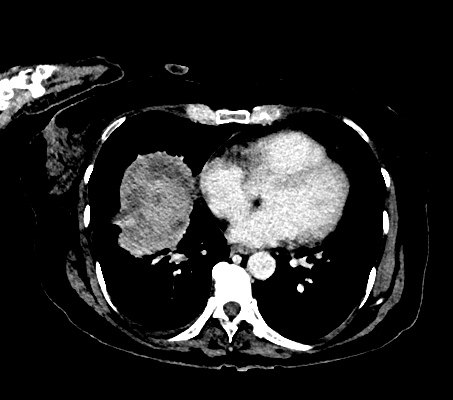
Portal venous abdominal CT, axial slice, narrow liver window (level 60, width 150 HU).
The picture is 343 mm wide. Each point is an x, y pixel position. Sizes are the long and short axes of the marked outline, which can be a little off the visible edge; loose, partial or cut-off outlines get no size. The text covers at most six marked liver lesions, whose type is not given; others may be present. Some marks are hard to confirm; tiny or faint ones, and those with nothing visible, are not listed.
- Findings: One marked liver lesion appears as at least two separate parts on this slice. (1a) Hypoattenuating part in the liver, at (158, 168). This slice passes near its upper end. (1b) Hypoattenuating part, in the liver, at (177, 226). It is larger on the slices below.
- Appearance: Part 1a is hypoattenuating to the liver parenchyma by about 25 HU (45 versus 70 HU). It could be a cluster of lesions or two adjacent lesions that have merged.